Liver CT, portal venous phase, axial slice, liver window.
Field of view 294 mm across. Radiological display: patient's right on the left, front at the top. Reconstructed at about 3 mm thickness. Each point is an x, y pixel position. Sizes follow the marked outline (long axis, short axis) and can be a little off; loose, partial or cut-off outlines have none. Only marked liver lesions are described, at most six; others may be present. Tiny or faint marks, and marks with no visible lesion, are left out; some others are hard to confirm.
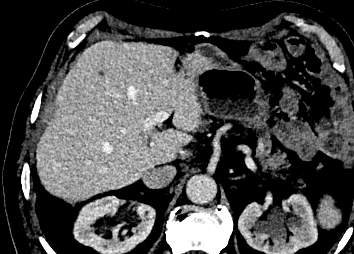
Description: A hypoattenuating focal lesion is seen in the liver; it measures about 5 mm on this slice. At this size it is too small to characterize. It lies at (101, 73).
Impression: Hypoattenuating focal lesion in the liver, 5 mm on this slice.